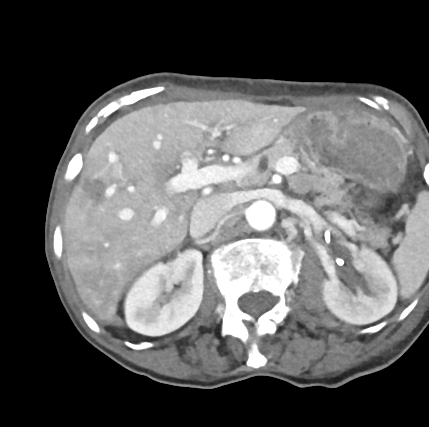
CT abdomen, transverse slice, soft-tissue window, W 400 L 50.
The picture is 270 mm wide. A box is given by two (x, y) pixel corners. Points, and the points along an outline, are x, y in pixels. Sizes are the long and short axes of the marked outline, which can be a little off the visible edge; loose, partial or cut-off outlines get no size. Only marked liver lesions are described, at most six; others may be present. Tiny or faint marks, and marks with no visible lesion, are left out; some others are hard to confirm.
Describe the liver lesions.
A hypoattenuating focal lesion is seen in the right lobe; it measures about 1.7 x 1.4 cm on this slice.
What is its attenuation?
It is hypoattenuating to the liver parenchyma by about 50 HU (80 versus 130 HU).
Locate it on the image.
Its edge follows (86, 179) (99, 179) (104, 183) (105, 192) (101, 201) (95, 202) (85, 194) (82, 185).